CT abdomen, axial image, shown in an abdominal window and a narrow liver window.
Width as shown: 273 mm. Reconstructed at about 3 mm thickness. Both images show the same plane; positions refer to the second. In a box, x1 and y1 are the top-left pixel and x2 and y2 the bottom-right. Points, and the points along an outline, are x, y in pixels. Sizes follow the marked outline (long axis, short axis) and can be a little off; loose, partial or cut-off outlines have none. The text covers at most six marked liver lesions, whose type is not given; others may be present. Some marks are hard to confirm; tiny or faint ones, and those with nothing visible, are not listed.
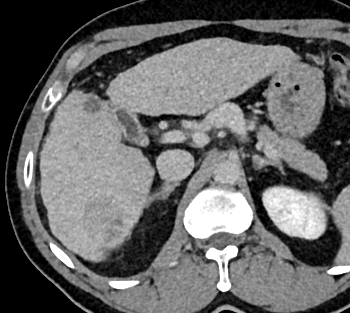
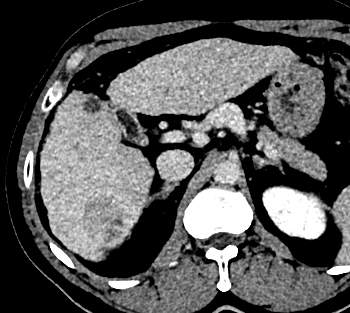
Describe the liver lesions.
This slice shows two marked liver lesions. (1) Ovoid hypoattenuating lesion, 36 by 27 mm, in the right lobe, posteriorly, outline 103,197 108,198 111,201 114,211 121,216 123,221 120,235 117,238 108,242 100,236 92,234 89,231 84,218 86,205 90,201. (2) Rounded hypoattenuating lesion, 14 by 13 mm, in the right hepatic lobe, toward the front, outline 91,96 96,98 100,103 100,109 98,111 88,112 83,108 84,102 88,97.
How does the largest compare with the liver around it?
Lesion 1 is hypoattenuating to the liver parenchyma by about 25 HU (95 versus 120 HU).